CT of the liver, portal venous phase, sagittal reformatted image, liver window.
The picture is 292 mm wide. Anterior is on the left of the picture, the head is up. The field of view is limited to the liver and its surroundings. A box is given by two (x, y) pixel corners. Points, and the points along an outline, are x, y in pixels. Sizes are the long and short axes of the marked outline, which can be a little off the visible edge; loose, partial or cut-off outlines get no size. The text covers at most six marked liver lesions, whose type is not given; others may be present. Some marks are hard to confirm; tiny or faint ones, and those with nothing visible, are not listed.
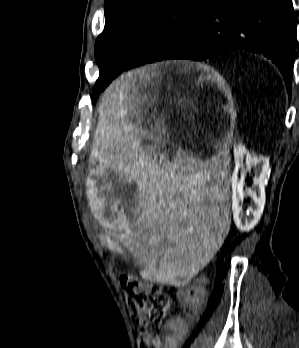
{"findings": "At least two marked liver lesions are seen on this plane. (1) Rounded hypoattenuating lesion, 113 x 107 mm, in the right hepatic lobe, subcapsular, within (124, 59)-(231, 165). (2) Large hypoattenuating mass lesion in the right liver lobe, at (121, 197).", "appearance": "Lesion 1 measures about 40 HU against about 95 HU in the liver around it. It enhances only in part, measuring from about 15 to 80 HU.", "impression": "Multiple liver lesions in the right lobe."}